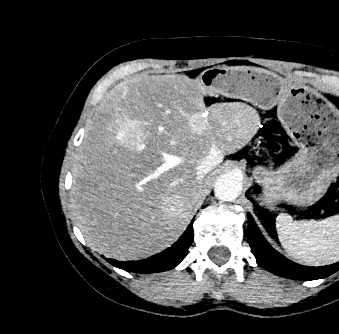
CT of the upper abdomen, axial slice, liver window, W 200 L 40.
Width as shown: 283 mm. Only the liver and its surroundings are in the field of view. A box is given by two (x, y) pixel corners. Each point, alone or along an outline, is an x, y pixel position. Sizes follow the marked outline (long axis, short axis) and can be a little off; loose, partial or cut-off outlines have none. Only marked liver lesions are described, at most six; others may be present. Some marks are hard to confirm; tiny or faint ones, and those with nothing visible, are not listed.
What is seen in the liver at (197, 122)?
Rounded hyperattenuating lesion in the left lobe, about 16 by 15 mm. Its attenuation is about 100 HU; the adjacent liver is about 70 HU.
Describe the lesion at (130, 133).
Round hyperattenuating lesion mainly in the right lobe. It is larger on the slices below. Its attenuation is about 100 HU; the adjacent liver is about 65 HU.